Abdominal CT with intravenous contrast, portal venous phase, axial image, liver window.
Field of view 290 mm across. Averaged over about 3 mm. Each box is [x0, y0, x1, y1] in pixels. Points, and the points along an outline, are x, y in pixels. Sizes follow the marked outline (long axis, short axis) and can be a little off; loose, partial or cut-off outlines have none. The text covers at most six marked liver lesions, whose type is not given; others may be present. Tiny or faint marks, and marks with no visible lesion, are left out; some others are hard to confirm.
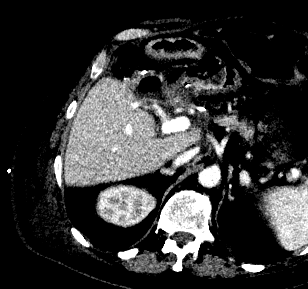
On this image: No liver lesion is outlined on this slice. The liver measures about 105 HU.